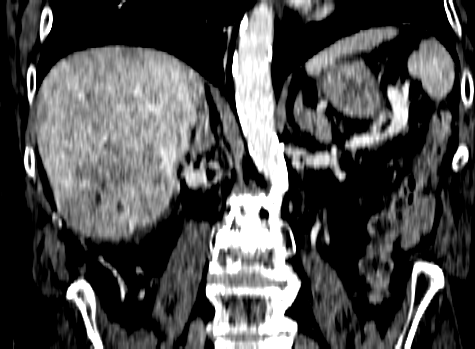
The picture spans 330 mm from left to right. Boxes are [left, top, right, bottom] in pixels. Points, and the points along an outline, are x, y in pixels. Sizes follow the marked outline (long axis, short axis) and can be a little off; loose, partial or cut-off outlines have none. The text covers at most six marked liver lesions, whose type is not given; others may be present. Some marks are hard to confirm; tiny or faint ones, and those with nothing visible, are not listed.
CT of the liver, portal venous phase, coronal reformat, liver window.
Two marked liver lesions are seen on this plane. (1) Large hypoattenuating mass lesion, in the right lobe, at (115, 195). (2) Hypoattenuating focal lesion, in the right hepatic lobe, at (127, 52). Lesion 1 measures about 85 HU against about 105 HU in the liver around it.